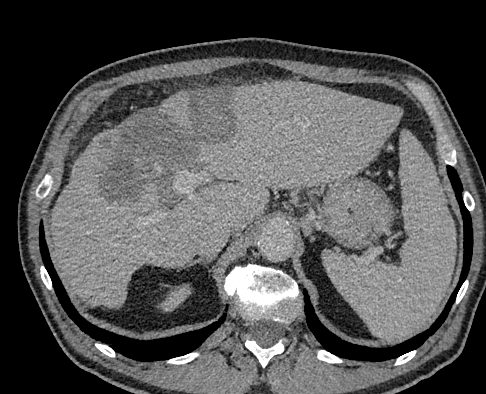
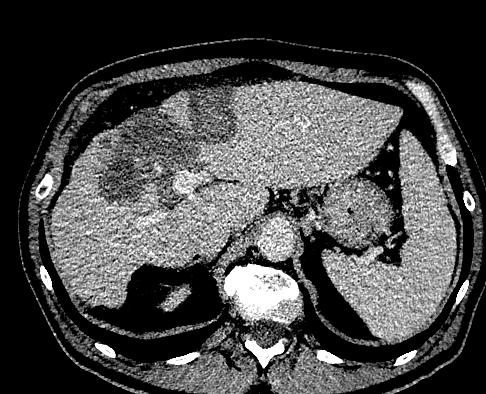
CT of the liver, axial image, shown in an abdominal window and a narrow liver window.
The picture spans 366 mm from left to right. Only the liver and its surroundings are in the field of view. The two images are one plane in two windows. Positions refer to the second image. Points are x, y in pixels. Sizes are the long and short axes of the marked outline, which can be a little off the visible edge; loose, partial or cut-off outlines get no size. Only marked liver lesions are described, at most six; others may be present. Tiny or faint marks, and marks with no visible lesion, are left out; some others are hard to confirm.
Findings: There is a lobulated hypoattenuating lesion in the liver, measuring about 12.4 x 5.4 cm overall. It measures about 40 HU against about 80 HU in the liver around it. It may consist of adjoining lesions.
Conclusion: Lobulated hypoattenuating lesion, 12.4 cm, in the liver.